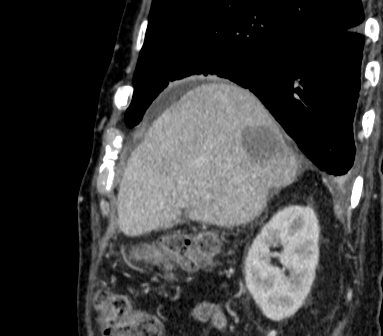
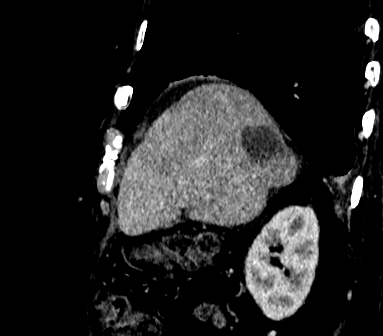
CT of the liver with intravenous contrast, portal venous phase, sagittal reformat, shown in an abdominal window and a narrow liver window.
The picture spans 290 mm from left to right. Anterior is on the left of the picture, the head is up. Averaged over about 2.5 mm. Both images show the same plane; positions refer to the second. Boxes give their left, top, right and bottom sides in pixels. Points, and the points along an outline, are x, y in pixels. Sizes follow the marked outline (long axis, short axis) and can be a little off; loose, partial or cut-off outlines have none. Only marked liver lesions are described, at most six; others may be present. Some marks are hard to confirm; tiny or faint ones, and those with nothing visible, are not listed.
Poorly enhancing, hypoattenuating lesion in the right lobe, posteriorly, about 3.5 x 2.8 cm. Its attenuation is about 45 HU; the adjacent liver is about 95 HU. Outline: (248, 126) (266, 126) (270, 128) (276, 135) (283, 148) (282, 154) (276, 155) (263, 163) (253, 162) (249, 158) (242, 145) (242, 132) (244, 128).